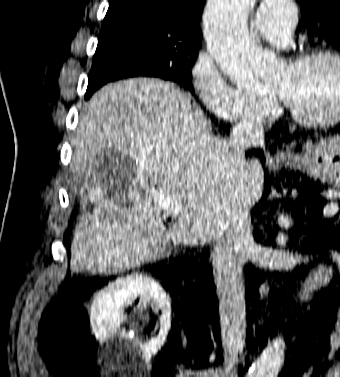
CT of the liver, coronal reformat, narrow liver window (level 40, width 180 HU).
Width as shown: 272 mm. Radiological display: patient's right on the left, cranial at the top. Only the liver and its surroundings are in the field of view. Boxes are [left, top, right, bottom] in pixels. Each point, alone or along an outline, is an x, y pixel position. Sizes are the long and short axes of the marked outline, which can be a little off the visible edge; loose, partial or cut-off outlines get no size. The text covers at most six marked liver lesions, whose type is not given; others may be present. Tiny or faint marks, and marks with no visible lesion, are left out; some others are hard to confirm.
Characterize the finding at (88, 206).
Oval hypoattenuating lesion in the right hepatic lobe, about 11 x 8 mm. It is hypoattenuating to the liver parenchyma by about 60 HU (0 versus 60 HU).
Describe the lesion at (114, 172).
Hypoattenuating lesion in the right lobe, about 54 x 40 mm. Its attenuation is about 30 HU; the adjacent liver is about 60 HU.